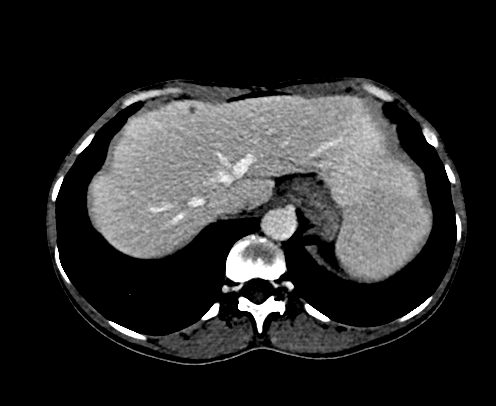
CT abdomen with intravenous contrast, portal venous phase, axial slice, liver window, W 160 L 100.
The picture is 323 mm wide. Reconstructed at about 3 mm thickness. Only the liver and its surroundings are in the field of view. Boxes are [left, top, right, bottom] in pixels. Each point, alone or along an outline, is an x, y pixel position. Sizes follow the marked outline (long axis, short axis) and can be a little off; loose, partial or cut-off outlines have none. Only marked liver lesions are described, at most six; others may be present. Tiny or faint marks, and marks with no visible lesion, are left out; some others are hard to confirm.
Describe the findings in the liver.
Hypoattenuating lesion in the liver, about 5 mm. At this size it is too small to characterize.
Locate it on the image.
It lies within [188, 105, 196, 112].